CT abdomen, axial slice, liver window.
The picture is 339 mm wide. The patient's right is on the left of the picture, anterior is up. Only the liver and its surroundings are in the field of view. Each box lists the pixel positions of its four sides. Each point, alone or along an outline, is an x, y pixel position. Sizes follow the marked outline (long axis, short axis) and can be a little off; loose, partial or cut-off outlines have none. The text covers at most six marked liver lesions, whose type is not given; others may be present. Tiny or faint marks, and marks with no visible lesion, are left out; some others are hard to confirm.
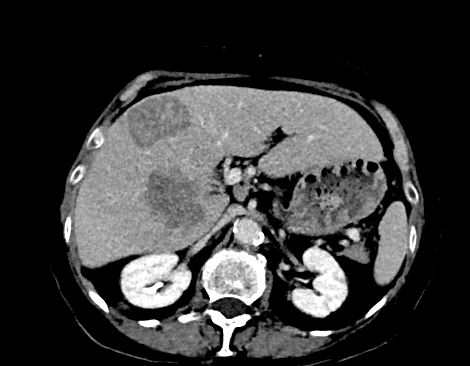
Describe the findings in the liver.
This slice shows two marked areas that join into one lesion outside it. (1a) Hypoattenuating part, 5.0 x 4.1 cm, in the liver, outline (173, 169) (179, 170) (189, 178) (197, 179) (200, 181) (204, 188) (204, 191) (200, 198) (200, 202) (204, 210) (204, 217) (201, 221) (187, 229) (168, 229) (165, 226) (163, 220) (152, 212) (151, 208) (144, 199) (144, 194) (147, 189) (150, 175) (155, 172) (167, 173). (1b) 4.7 x 3.5 cm oval hypoattenuating part in the liver, outline (162, 95) (175, 96) (186, 107) (188, 112) (189, 125) (174, 135) (167, 136) (155, 141) (150, 146) (141, 147) (137, 145) (131, 137) (125, 123) (126, 118) (129, 114) (139, 109) (148, 99).
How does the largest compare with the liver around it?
Part 1a measures about 70 HU against about 100 HU in the liver around it.